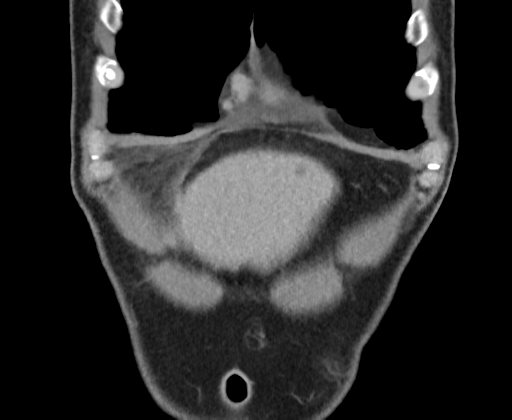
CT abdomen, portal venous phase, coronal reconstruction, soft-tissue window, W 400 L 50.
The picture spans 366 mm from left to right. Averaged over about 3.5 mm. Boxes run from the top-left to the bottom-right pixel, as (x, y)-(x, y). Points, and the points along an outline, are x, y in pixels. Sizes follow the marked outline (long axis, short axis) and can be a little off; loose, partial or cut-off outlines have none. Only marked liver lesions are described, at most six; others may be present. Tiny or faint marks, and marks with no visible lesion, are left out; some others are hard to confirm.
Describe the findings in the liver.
This plane shows a hypoattenuating lesion in the left liver lobe, about 0.8 cm. It is too small to characterize.
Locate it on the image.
Location on the image: (295, 166)-(305, 175).